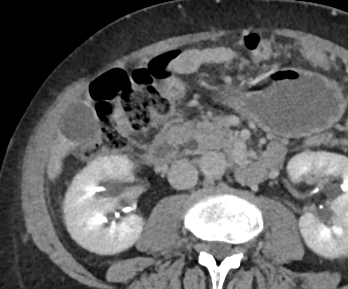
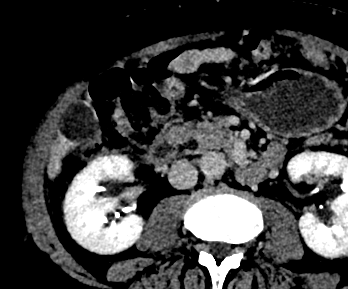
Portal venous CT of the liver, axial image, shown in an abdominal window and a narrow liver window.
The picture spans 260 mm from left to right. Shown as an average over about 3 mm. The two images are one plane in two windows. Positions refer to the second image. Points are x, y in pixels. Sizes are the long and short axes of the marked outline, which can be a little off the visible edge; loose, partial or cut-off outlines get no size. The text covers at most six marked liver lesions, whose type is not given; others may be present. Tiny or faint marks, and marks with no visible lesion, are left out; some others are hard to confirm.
This slice shows a round focal lesion in the right liver lobe, about 25 x 25 mm.